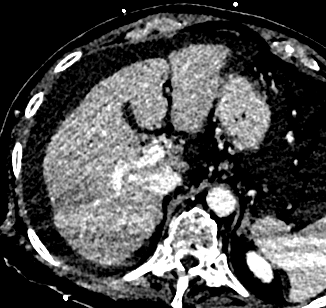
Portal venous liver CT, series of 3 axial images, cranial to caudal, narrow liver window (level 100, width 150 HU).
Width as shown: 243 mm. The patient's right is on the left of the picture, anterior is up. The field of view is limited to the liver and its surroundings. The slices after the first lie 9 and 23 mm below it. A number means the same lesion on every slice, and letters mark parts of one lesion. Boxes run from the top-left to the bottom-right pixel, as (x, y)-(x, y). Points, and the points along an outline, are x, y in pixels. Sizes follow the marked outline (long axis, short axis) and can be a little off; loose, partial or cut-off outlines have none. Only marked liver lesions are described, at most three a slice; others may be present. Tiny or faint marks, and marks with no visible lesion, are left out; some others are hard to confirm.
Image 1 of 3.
(1) There is an ovoid hypoattenuating focal lesion in the right hepatic lobe, measuring about 26 by 15 mm. Its attenuation is about 95 HU; the adjacent liver is about 115 HU. Position: (56, 187)-(89, 208).
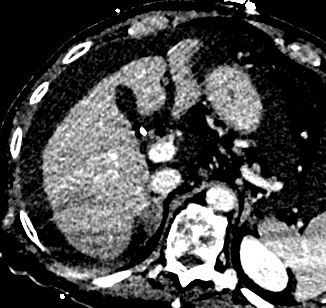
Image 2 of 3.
(1) A faintly hypoattenuating lesion is seen in the right hepatic lobe. Its attenuation is about 100 HU; the adjacent liver is about 115 HU. Location on the image: (74, 196).
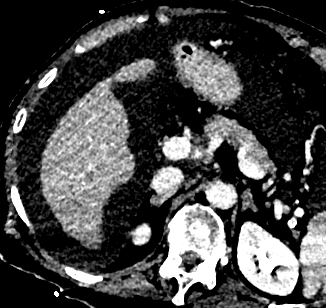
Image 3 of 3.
No marked lesion here. The liver measures about 120 HU.
Summary: One marked liver lesion is seen on these slices in the right lobe.